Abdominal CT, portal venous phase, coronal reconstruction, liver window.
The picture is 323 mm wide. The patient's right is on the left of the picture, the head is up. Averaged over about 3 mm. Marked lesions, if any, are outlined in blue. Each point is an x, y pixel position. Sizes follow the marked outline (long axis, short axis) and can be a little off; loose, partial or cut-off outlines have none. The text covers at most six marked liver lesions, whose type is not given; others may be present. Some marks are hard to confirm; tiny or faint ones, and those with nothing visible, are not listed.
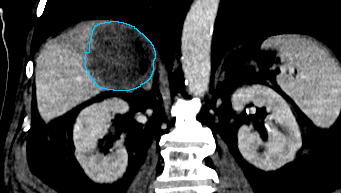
Description: This plane shows a rounded hypoattenuating lesion mainly in the right lobe, about 7.0 x 6.3 cm. It measures about 30 HU against about 95 HU in the liver around it. Its attenuation is heterogeneous, from about -5 to 50 HU.
Conclusion: Rounded hypoattenuating lesion mainly in the right lobe, 7.0 cm on this plane.